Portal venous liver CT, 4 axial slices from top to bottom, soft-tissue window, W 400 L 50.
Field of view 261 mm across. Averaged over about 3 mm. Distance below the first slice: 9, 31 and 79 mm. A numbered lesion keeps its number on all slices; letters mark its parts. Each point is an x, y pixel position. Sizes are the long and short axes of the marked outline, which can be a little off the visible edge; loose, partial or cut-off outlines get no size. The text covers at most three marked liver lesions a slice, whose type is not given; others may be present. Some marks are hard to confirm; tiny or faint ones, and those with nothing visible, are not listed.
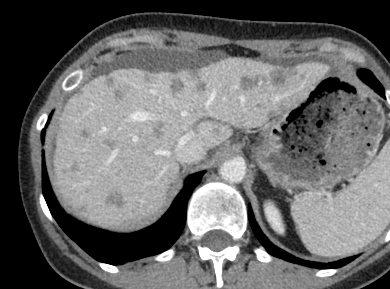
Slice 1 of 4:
At least nine marked liver lesions are seen on this slice. (1) Hypoattenuating lesion in the left hepatic lobe, at (262, 83). (2) Hypoattenuating focal lesion, 12 x 10 mm, in the right lobe, toward the back, at (115, 198). (3) 10 x 9 mm round hypoattenuating lesion in the liver, at (177, 85). Lesion 1 measures about 80 HU against about 125 HU in the liver around it.
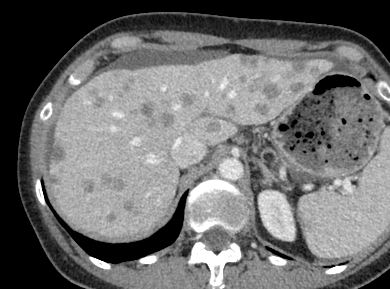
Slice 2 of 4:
More than 12 liver lesions are marked on this slice. (4) Hypoattenuating focal lesion in the liver, at (166, 119). (1) Hypoattenuating lesion, in the left liver lobe, at (270, 90). (5) Hypoattenuating lesion, 15 x 8 mm, in the right hepatic lobe, at (117, 183). Lesion 4's attenuation is about 75 HU; the adjacent liver is about 125 HU.
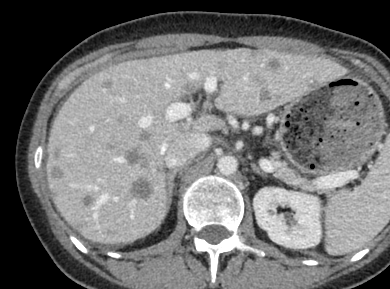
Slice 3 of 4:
This slice shows nine marked liver lesions. (6) Rounded poorly enhancing, hypoattenuating lesion, 16 x 14 mm, in the right hepatic lobe, posteriorly, at (141, 189). (7) 17 x 11 mm ovoid hypoattenuating focal lesion in the right hepatic lobe, at (134, 156). (8) 9 mm hypoattenuating lesion in the right liver lobe, at (56, 172). At this size, lesion 8 is too small to characterize. Lesion 6 is hypoattenuating to the liver parenchyma by about 75 HU (50 versus 125 HU). Its margin is well defined.
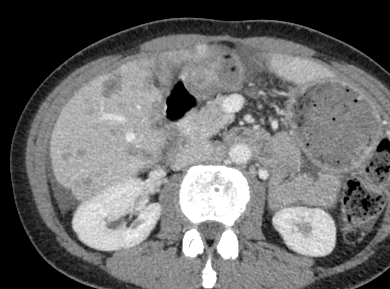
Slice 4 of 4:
Five marked liver lesions are seen on this slice. (9) 18 x 12 mm oval hypoattenuating focal lesion in the right liver lobe, anteriorly, at (112, 85). (10) Hypoattenuating focal lesion, in the right hepatic lobe, at (135, 151). (11) Hypoattenuating focal lesion in the right liver lobe, at (85, 183). Lesion 9's attenuation is about 65 HU; the adjacent liver is about 120 HU.
IMPRESSION: The scan holds more than 15 marked liver lesions in both lobes.